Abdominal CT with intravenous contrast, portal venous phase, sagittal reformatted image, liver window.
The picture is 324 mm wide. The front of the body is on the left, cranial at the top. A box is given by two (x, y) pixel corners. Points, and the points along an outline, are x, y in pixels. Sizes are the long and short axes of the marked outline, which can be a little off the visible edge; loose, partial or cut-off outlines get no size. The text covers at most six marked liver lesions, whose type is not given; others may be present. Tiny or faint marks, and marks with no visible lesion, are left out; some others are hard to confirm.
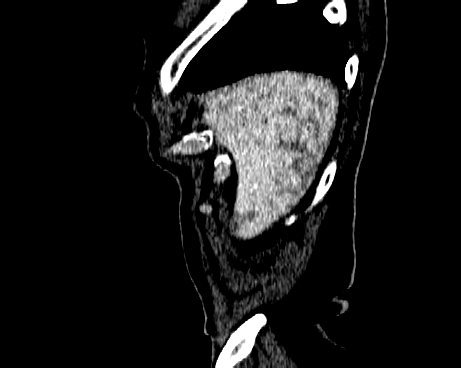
{"findings": "There is a hypoattenuating lesion in the right lobe, posteriorly.", "appearance": "It is hypoattenuating to the liver parenchyma by about 25 HU (100 versus 125 HU). It shows heterogeneous contrast enhancement, from about 70 to 130 HU. Its outline is notched, as when neighboring lesions touch.", "position": "(303, 161).", "impression": "Hypoattenuating lesion in the right lobe."}